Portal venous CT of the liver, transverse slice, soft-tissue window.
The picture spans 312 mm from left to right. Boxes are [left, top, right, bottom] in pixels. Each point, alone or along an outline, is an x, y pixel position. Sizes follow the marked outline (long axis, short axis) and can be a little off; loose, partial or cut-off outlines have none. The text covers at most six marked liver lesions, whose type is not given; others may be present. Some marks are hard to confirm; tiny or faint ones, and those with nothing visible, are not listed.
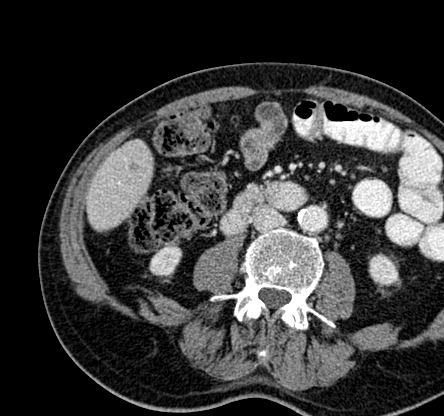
FINDINGS: There is a hypoattenuating focal lesion in the right lobe, measuring about 6 mm. At this size it is too small to characterize. Position: [130, 163, 137, 170].
IMPRESSION: Hypoattenuating focal lesion in the right lobe, 6 mm on this slice.